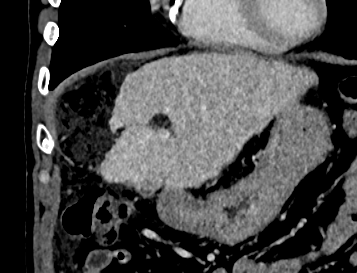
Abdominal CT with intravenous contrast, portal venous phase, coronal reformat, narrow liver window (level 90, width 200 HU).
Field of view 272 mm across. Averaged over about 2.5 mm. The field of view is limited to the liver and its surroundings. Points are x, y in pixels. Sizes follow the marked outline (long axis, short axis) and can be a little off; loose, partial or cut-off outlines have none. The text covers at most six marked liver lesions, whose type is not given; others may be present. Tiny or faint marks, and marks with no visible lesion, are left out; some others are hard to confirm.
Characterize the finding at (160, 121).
Round hypoattenuating focal lesion in the liver, about 1.6 x 1.3 cm. It is hypoattenuating to the liver parenchyma by about 90 HU (20 versus 110 HU). It is well circumscribed.
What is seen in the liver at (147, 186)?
Hypoattenuating lesion in the liver. It is hypoattenuating to the liver parenchyma by about 20 HU (85 versus 105 HU).